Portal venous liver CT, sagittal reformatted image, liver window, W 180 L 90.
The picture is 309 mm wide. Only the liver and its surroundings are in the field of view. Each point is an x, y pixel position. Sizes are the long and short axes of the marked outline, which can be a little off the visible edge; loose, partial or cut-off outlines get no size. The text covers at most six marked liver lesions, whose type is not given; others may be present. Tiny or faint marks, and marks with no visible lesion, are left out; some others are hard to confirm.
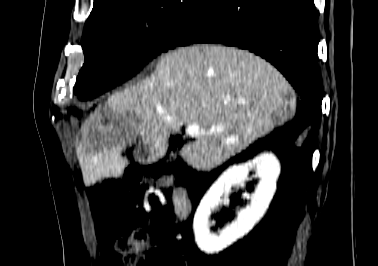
FINDINGS: Four focal liver lesions are marked on this plane. (1) Hypoattenuating mass lesion, 5.6 x 4.0 cm, mostly in the right hepatic lobe, at (107, 129). (2) 1.3 x 1.0 cm hypoattenuating lesion in the right hepatic lobe, toward the back, subcapsular, at (277, 117). (3) Hypoattenuating lesion, 0.9 cm, in the right hepatic lobe, toward the back, at (288, 96). (4) Hypoattenuating lesion in the right liver lobe, at (144, 151). At this size, lesion 3 is too small to characterize. Lesion 1 is hypoattenuating to the liver parenchyma by about 30 HU (85 versus 115 HU).
Summary: Four liver lesions in the right lobe, the largest 5.6 cm on this plane. All are hypoattenuating to the liver.